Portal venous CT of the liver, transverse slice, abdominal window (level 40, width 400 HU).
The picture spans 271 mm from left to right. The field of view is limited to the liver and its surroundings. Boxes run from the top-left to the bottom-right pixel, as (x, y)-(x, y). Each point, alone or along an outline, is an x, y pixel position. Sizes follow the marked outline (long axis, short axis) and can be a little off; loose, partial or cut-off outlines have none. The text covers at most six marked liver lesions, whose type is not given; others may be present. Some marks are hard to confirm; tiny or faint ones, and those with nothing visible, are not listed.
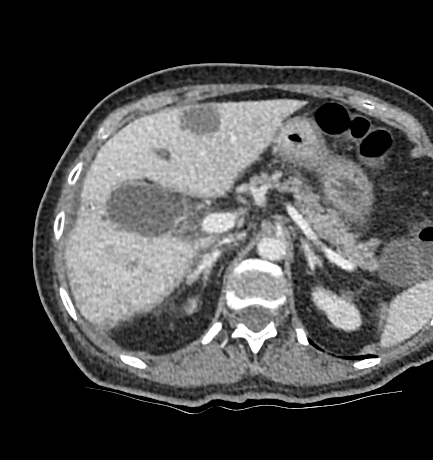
{"findings": "Hypoattenuating lesion in the liver, about 26 x 21 mm.", "appearance": "It is hypoattenuating to the liver parenchyma by about 95 HU (40 versus 135 HU). Its margin is well defined.", "position": "(180, 103)-(219, 135).", "impression": "Hypoattenuating lesion in the liver, up to 2.6 cm here."}